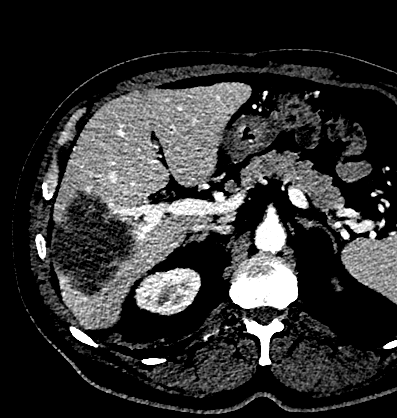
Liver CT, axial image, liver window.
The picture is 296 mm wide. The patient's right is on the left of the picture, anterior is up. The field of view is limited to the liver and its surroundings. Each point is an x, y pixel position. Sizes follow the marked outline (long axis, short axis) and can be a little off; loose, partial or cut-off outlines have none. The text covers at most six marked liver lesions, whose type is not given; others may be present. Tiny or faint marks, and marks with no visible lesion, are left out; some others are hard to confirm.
- Findings: There is a hypoattenuating mass in the right hepatic lobe, measuring about 78 by 64 mm.
- Appearance: It measures about 35 HU against about 100 HU in the liver around it.
- Impression: Hypoattenuating mass in the right hepatic lobe, up to 7.8 cm here.